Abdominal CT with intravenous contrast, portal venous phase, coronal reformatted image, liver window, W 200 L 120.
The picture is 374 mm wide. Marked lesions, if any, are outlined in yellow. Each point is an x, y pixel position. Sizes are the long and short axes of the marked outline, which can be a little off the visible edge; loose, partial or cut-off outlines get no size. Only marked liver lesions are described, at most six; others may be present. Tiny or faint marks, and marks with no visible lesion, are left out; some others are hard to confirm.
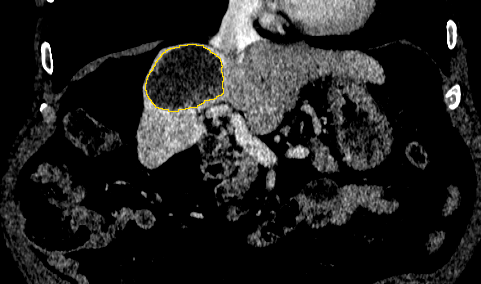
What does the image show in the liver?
This plane shows a poorly enhancing, hypoattenuating mass in the liver, about 6.2 x 4.9 cm.
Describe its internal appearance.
It is hypoattenuating to the liver parenchyma by about 90 HU (45 versus 135 HU).